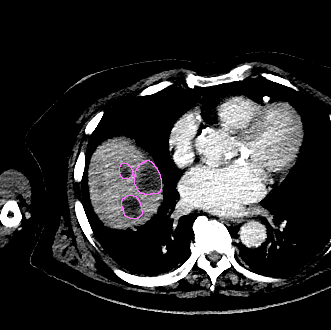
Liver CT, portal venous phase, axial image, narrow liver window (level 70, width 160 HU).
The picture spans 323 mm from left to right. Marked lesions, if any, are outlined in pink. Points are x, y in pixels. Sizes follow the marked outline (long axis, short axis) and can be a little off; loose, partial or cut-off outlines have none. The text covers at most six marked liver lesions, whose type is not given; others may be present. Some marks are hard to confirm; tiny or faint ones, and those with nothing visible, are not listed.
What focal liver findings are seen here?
This slice shows three marked areas, which belong to two liver lesions. (1a) 32 x 25 mm hypoattenuating part mainly in the right lobe, abutting the liver capsule, at (147, 179). (2) 23 x 19 mm hypoattenuating lesion in the right hepatic lobe, at (131, 206). (1b) 14 x 12 mm hypoattenuating part in the right liver lobe, at (125, 171).
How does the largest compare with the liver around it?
Part 1a measures about 25 HU against about 75 HU in the liver around it.